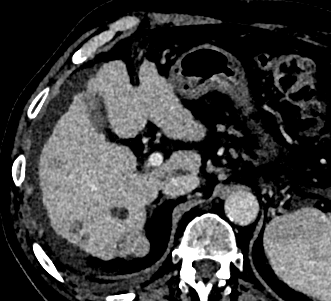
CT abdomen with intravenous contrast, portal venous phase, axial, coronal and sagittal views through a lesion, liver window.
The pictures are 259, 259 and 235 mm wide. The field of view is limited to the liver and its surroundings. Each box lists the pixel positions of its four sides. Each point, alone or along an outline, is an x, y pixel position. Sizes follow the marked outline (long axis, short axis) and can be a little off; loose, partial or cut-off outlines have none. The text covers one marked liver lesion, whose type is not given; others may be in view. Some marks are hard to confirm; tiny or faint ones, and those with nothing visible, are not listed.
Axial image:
This slice shows an ovoid hypoattenuating focal lesion in the right lobe, toward the back, about 15 x 10 mm. Its attenuation is about 25 HU; the adjacent liver is about 100 HU. It is well defined. Its edge follows (113, 207) (125, 208) (128, 211) (127, 216) (124, 219) (119, 219) (112, 216) (110, 210).
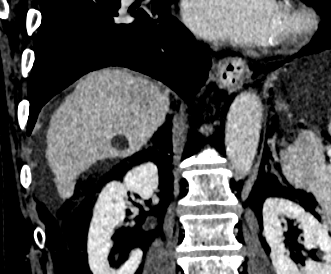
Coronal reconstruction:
15 x 12 mm. Its outline runs through (117, 134) (122, 134) (126, 138) (128, 146) (125, 149) (120, 150) (110, 144) (111, 138) (116, 136).
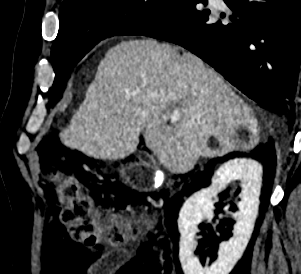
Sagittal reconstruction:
12 x 9 mm. Its edge follows (211, 136) (215, 137) (218, 141) (218, 149) (211, 149) (208, 146) (208, 140).
Impression: The lesion has a longest axial diameter of 15 mm over all slices, spans 13 mm from top to bottom and holds about 1 mL.